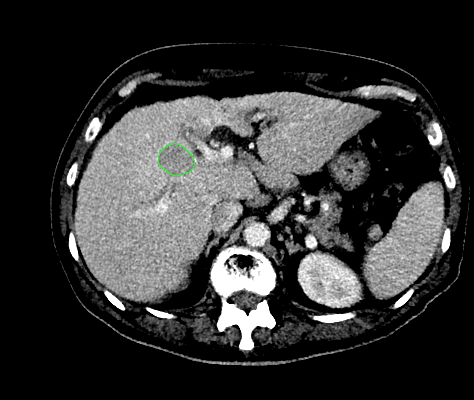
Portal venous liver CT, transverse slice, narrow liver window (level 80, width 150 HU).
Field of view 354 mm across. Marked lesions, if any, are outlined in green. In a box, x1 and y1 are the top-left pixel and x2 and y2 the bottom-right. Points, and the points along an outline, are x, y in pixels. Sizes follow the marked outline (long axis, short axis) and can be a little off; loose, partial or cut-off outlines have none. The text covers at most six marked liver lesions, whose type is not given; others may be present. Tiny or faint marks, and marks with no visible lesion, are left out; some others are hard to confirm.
There is a slightly hypoattenuating lesion in the liver, measuring about 2.7 x 2.2 cm. It is hypoattenuating to the liver parenchyma by about 10 HU (90 versus 100 HU).